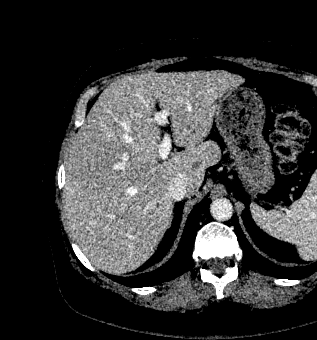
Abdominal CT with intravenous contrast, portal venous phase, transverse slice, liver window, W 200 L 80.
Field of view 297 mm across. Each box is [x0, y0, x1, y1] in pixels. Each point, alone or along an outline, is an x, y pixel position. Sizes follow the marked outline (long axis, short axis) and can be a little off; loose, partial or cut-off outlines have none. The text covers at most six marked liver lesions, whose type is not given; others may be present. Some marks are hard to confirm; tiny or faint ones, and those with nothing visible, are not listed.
A hypoattenuating lesion is seen in the liver; it measures about 6 mm on this slice. It is too small to characterize. Its bounding box is [194, 162, 199, 166].